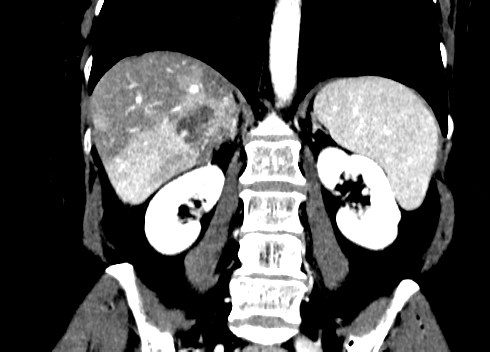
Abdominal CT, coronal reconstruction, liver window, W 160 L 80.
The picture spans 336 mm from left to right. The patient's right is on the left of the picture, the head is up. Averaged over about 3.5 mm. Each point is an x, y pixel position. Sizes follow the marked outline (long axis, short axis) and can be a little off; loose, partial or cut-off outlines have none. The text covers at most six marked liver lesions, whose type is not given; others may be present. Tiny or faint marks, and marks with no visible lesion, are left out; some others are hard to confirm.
There is a hypoattenuating mass lesion mostly in the right hepatic lobe. It is hypoattenuating to the liver parenchyma by about 30 HU (75 versus 105 HU). Its attenuation is heterogeneous, from about 50 to 115 HU. Position: (198, 127).